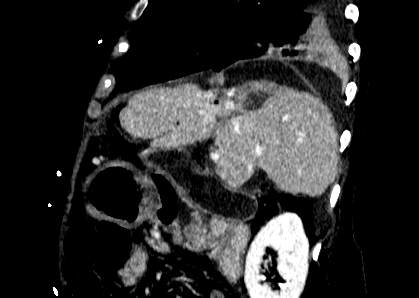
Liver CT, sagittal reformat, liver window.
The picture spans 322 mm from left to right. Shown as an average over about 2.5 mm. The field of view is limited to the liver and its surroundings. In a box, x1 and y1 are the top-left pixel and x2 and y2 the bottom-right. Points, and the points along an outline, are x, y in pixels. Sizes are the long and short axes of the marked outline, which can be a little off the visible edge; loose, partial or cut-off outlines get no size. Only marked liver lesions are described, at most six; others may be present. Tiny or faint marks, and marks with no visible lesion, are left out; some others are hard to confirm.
There is a hypoattenuating lesion in the right hepatic lobe. Its attenuation is about 75 HU; the adjacent liver is about 115 HU. It is heterogeneous, ranging from about 35 to 110 HU. Location on the image: (252, 95).